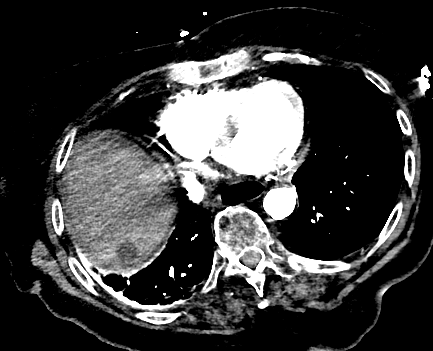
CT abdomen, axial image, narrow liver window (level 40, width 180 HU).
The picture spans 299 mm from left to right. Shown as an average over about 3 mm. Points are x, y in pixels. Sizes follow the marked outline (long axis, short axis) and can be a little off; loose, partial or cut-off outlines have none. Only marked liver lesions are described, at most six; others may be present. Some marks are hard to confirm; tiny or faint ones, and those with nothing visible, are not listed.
- Findings: Hypoattenuating lesion in the right liver lobe, toward the back.
- Appearance: Its attenuation is about 15 HU; the adjacent liver is about 55 HU.
- Position: It lies at (127, 253).
- Impression: Hypoattenuating lesion in the right liver lobe.